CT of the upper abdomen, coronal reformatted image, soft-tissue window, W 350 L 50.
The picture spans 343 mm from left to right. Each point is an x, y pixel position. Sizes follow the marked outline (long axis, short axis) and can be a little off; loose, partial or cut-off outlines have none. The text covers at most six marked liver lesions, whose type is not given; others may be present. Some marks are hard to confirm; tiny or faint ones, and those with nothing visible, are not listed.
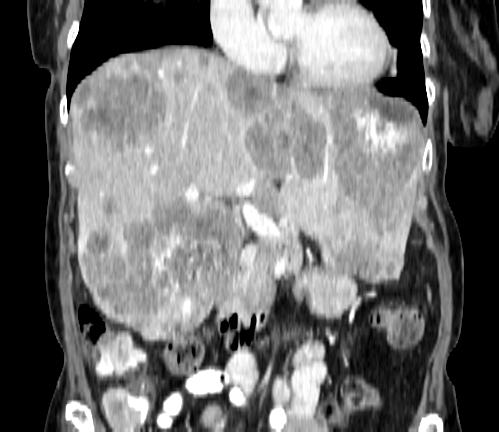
- Findings: There are at least seven marked areas on this plane; they are parts of at least three liver lesions. (1a) Large hypoattenuating part, in the left lobe, at (376, 145). (1b) Large hypoattenuating part, in the liver, at (193, 250). (1c) 65 x 58 mm hypoattenuating part mostly in the right hepatic lobe, subcapsular, at (123, 108). (1d) Lobulated hypoattenuating part in the left hepatic lobe, at (360, 257). (2) Round hypoattenuating lesion, 10 x 9 mm, in the right liver lobe, at (110, 206). (3) Hypoattenuating focal lesion, 10 x 8 mm, in the liver, at (203, 58).
- Appearance: Part 1a measures about 95 HU against about 140 HU in the liver around it. Its attenuation is heterogeneous, from about 60 to 165 HU. It may consist of adjoining lesions.
- Impression: Multiple liver lesions in both lobes. All are hypoattenuating to the liver.